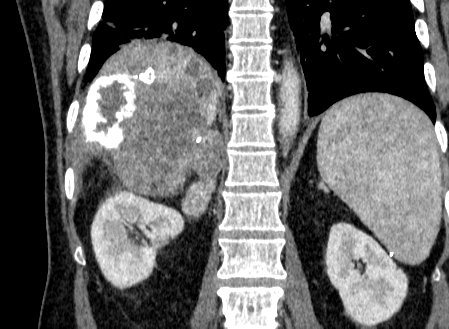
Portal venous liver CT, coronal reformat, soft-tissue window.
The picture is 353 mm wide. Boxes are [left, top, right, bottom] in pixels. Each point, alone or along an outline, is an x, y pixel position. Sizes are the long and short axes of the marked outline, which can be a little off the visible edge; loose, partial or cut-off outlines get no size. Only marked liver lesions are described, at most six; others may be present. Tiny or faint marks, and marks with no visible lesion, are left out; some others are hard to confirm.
FINDINGS: Large heterogeneous lesion in the right lobe, subcapsular. It contains markedly hyperattenuating material (over 500 HU) at (114, 136). It lies at (144, 119).
Conclusion: Large heterogeneous lesion in the right lobe on this plane.